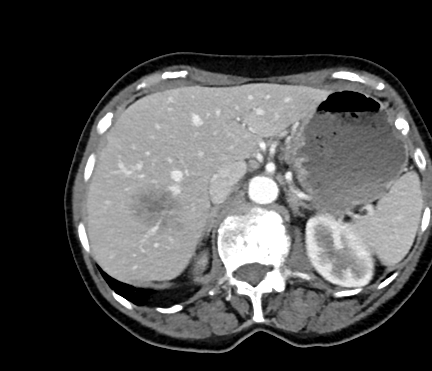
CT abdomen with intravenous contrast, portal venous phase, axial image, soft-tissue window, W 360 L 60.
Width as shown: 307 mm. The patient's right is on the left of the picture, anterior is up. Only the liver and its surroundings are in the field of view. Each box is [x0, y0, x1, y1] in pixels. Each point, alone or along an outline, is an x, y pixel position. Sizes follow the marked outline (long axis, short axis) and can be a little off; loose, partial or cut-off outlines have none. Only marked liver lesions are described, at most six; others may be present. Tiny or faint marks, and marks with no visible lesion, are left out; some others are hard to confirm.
FINDINGS: This slice shows a hypoattenuating mass in the right hepatic lobe, about 36 by 29 mm. It is hypoattenuating to the liver parenchyma by about 35 HU (80 versus 115 HU). Its bounding box is [133, 186, 180, 227].
Summary: Hypoattenuating mass, 3.6 cm, in the right hepatic lobe.